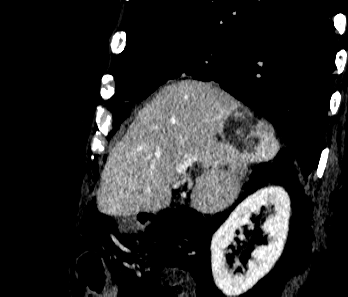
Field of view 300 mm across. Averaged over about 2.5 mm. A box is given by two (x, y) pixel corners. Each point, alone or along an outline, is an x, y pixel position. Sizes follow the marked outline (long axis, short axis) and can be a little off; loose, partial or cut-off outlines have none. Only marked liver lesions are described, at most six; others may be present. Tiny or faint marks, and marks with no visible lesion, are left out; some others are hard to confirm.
CT of the upper abdomen with intravenous contrast, portal venous phase, sagittal reconstruction, narrow liver window (level 100, width 160 HU).
Findings: This plane shows a round hypoattenuating mass lesion in the right hepatic lobe, posteriorly, subcapsular, about 4.1 x 3.7 cm. It is hypoattenuating to the liver parenchyma by about 45 HU (65 versus 110 HU). It enhances unevenly, from about 40 to 105 HU. It lies within (222, 108)-(264, 152).
Conclusion: Round hypoattenuating mass lesion in the right hepatic lobe, 4.1 cm on this plane.